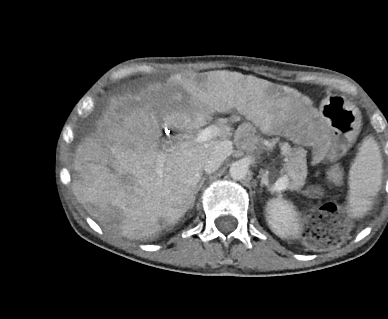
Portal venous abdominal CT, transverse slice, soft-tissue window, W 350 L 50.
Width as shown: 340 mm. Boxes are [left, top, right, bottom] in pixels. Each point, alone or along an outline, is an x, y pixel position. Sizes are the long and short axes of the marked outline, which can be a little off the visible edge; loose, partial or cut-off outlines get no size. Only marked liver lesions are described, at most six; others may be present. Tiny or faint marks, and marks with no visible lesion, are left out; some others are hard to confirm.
There are seven marked areas on this slice; they are parts of six liver lesions. (1a) Large hypoattenuating part, in the liver, at (165, 101). (1b) Oval hypoattenuating, poorly enhancing part, 31 by 20 mm, in the right lobe, outline 91,205 99,206 113,205 118,207 122,211 123,214 121,223 115,228 106,226 91,211 90,209. (2) 14 by 11 mm hypoattenuating focal lesion in the right liver lobe, outline 120,175 130,176 132,179 132,184 129,186 123,186 119,182 118,179. (3) 11 by 8 mm poorly enhancing, hypoattenuating lesion in the left liver lobe, outline 195,74 203,75 204,80 201,82 196,82 192,77. (4) Hypoattenuating, poorly enhancing focal lesion in the left lobe, subcapsular, at (273, 89). (5) Hypoattenuating lesion, 9 mm, in the right lobe, outline 159,218 163,218 166,221 165,226 161,227 158,224 157,222. Part 1a is hypoattenuating to the liver parenchyma by about 25 HU (55 versus 80 HU). It may consist of adjoining lesions.